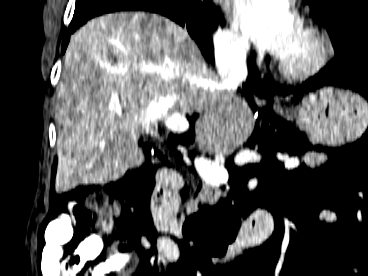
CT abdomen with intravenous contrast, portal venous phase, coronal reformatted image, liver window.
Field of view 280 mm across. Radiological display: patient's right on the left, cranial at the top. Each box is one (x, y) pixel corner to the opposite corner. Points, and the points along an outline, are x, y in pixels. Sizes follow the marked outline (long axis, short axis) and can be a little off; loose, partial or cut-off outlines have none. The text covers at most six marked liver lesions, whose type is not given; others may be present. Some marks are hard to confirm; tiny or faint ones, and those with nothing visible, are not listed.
There is a mildly hypoattenuating lesion in the right hepatic lobe. It is hypoattenuating to the liver parenchyma by about 15 HU (105 versus 120 HU). It lies at (90, 82).